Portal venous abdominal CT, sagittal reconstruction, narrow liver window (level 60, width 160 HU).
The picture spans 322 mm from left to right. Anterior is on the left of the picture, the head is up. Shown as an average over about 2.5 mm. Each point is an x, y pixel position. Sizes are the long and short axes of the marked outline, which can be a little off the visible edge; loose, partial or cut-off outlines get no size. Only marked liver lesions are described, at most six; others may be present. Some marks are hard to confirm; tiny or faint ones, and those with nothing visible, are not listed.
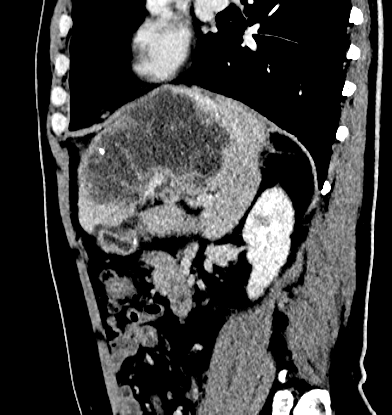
A lobulated hypoattenuating lesion is seen in the liver; it measures about 12.6 x 8.8 cm overall on this plane. It measures about 35 HU against about 85 HU in the liver around it. It may consist of adjoining lesions. A markedly hyperattenuating focus of over 300 HU lies within it.